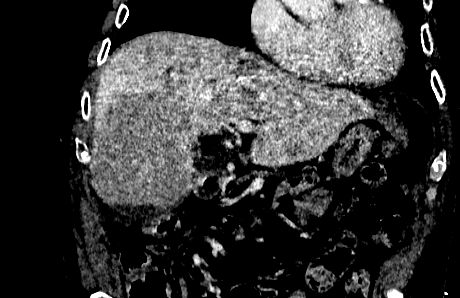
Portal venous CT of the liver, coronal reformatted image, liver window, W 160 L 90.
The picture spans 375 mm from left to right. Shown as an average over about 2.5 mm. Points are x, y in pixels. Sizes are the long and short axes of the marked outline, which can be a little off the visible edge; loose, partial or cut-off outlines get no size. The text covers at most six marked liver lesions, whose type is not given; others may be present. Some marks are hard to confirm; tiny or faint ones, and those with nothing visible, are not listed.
{"findings": "This plane shows five marked areas, which belong to four liver lesions. (1) Large hypoattenuating lesion, mainly in the right lobe, at (134, 162). (2a) Hypoattenuating part, in the left liver lobe, at (250, 64). Only its margin lies in this plane. (3) Round hypoattenuating focal lesion, 11 x 10 mm, in the left lobe, at (291, 149). (4) 7 mm hypoattenuating focal lesion in the right lobe, at (148, 50). (2b) Hypoattenuating part in the left hepatic lobe, at (274, 87). This plane passes near its edge.", "appearance": "Lesion 1 is hypoattenuating to the liver parenchyma by about 25 HU (85 versus 110 HU). It may consist of adjoining lesions.", "impression": "Multiple liver lesions in both lobes. All are hypoattenuating to the liver."}